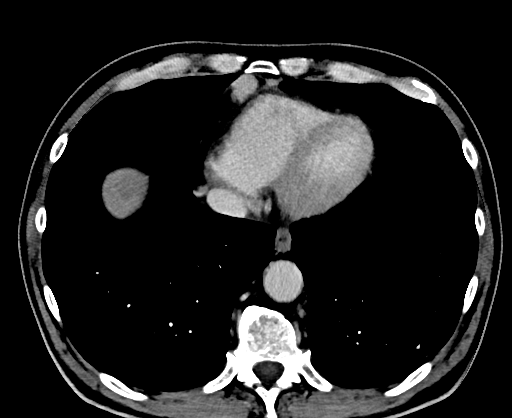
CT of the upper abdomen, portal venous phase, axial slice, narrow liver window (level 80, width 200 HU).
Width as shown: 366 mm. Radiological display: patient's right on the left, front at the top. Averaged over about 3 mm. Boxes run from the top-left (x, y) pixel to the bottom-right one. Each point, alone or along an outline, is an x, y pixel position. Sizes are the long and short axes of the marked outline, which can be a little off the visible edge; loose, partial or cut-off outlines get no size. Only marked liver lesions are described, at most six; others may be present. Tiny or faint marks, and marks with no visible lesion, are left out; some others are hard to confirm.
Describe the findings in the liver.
A hypoattenuating mass lesion is seen in the right lobe. It is larger on the slices below.
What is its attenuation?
It is hypoattenuating to the liver parenchyma by about 40 HU (70 versus 110 HU).
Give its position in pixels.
It lies at (127, 187).